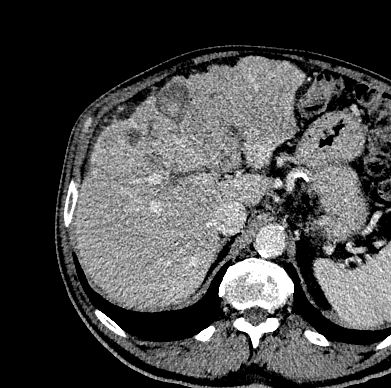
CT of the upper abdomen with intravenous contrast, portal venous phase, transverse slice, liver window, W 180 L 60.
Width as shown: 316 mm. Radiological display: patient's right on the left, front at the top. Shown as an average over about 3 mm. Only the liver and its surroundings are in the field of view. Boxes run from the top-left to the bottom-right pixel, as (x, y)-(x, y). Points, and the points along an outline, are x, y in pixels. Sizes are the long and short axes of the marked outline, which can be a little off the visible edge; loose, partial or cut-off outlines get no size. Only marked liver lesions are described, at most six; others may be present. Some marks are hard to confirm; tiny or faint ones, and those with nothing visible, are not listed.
{"findings": "This slice shows at least three marked areas, which belong to at least two liver lesions. (1a) Hypoattenuating part, in the liver, at (173, 102). This slice passes near its lower end. (1b) Hypoattenuating part in the left lobe, at (235, 134). It is larger on the slices above. (2) Rounded hypoattenuating focal lesion, 1.4 x 1.2 cm, in the right hepatic lobe, within (126, 129)-(140, 145).", "appearance": "Part 1a's attenuation is about 45 HU; the adjacent liver is about 70 HU.", "impression": "Multiple liver lesions in both lobes. All are hypoattenuating to the liver."}